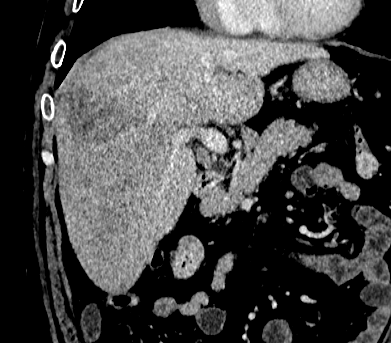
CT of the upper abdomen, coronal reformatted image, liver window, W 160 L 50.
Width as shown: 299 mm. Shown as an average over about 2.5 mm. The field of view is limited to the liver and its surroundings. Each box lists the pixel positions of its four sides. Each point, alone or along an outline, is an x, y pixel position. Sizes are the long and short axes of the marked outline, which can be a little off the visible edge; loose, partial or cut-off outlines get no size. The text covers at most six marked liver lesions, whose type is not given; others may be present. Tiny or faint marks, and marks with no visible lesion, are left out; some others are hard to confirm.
There is a large slightly hypoattenuating lesion in the right liver lobe. It is hypoattenuating to the liver parenchyma by about 15 HU (45 versus 60 HU). Location on the image: (88, 118).